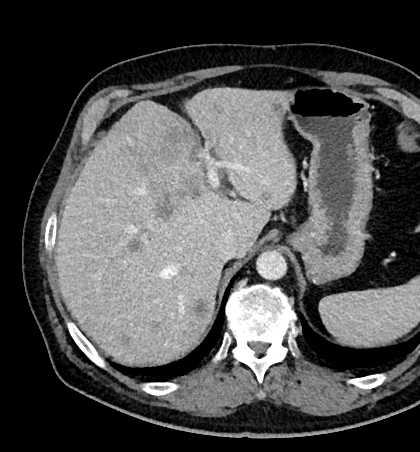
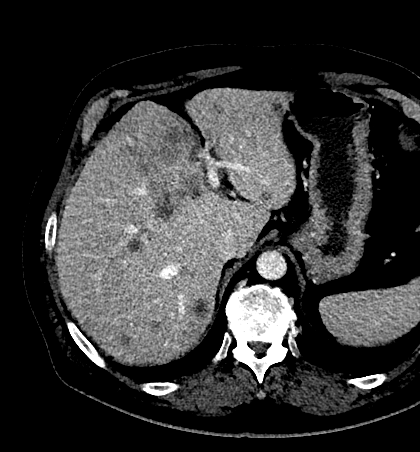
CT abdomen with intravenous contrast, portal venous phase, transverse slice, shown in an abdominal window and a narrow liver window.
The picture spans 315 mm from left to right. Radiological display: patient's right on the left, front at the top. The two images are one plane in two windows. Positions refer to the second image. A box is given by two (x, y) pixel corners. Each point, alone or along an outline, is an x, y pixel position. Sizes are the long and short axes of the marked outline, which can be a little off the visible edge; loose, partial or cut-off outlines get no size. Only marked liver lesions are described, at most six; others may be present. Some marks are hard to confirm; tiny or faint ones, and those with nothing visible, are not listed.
Description: There are at least eight marked areas on this slice; they are parts of at least seven liver lesions. (1a) Large hypoattenuating part in the liver, at (171, 139). (2) 14 x 14 mm rounded hypoattenuating, poorly enhancing focal lesion in the right lobe, toward the back, within (191, 299)-(209, 317). (3) 12 x 10 mm rounded hypoattenuating, poorly enhancing focal lesion in the right hepatic lobe, within (127, 238)-(142, 251). (4) Hypoattenuating lesion, 9 mm, in the left hepatic lobe, within (260, 192)-(271, 201). (5) 8 mm hypoattenuating focal lesion in the right liver lobe, toward the back, within (120, 335)-(130, 344). (6) 6 mm hypoattenuating focal lesion in the right hepatic lobe, posteriorly, within (152, 322)-(159, 329). At this size, lesion 6 is too small to characterize. Part 1a is hypoattenuating to the liver parenchyma by about 20 HU (90 versus 110 HU). Its outline is notched, as when neighboring lesions touch.
Impression: Multiple liver lesions in both lobes. All are hypoattenuating to the liver.